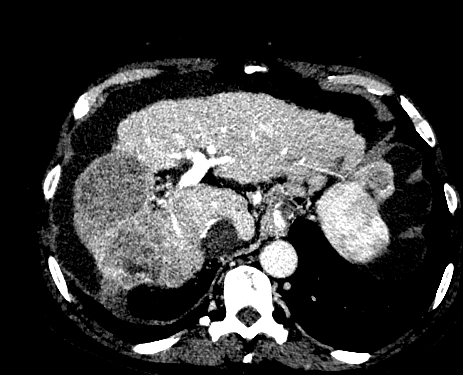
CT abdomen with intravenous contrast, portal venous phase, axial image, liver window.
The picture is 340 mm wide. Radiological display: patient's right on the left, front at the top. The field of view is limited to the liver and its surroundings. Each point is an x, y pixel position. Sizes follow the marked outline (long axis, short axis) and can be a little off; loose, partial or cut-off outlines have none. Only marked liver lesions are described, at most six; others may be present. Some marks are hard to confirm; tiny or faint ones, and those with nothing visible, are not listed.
On this image: This slice shows two marked liver lesions. (1) Rounded hypoattenuating lesion, 59 x 49 mm, in the right hepatic lobe, at (112, 188). (2) 42 x 37 mm round hypoattenuating mass in the right hepatic lobe, at (138, 252). Lesion 1 measures about 85 HU against about 110 HU in the liver around it.
Summary: Two liver lesions in the right lobe, the largest 5.9 cm on this slice.